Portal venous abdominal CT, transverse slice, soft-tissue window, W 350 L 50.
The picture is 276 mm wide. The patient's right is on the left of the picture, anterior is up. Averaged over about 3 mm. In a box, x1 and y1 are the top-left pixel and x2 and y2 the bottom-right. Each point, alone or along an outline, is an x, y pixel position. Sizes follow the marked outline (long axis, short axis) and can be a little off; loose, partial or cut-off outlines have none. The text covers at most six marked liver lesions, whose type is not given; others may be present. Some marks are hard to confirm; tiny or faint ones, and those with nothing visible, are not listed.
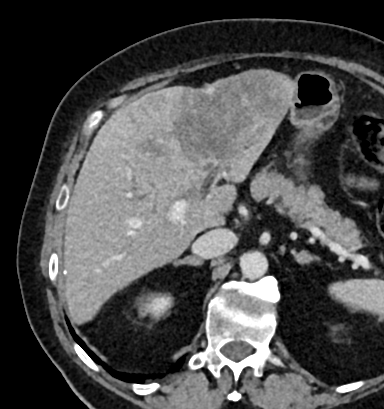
This slice shows a large poorly enhancing, hypoattenuating mass lesion mostly in the left hepatic lobe, subcapsular. It measures about 60 HU against about 95 HU in the liver around it. Its outline is notched, as when neighboring lesions touch. It lies at (219, 122).